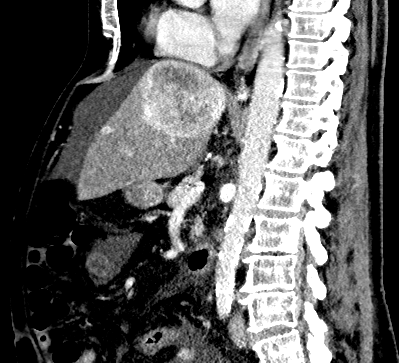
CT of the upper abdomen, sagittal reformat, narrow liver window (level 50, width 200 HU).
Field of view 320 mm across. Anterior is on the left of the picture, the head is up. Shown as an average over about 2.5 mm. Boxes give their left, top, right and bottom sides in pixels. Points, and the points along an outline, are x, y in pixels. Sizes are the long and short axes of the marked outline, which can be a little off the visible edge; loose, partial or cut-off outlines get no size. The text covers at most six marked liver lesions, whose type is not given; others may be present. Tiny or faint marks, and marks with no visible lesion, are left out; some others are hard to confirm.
Findings: Large faintly hyperattenuating lesion mostly in the left hepatic lobe. It is hyperattenuating to the liver parenchyma by about 15 HU (85 versus 70 HU). Its attenuation is heterogeneous, from about 45 to 115 HU. It lies at (180, 99).
Impression: Large faintly hyperattenuating lesion mostly in the left hepatic lobe.